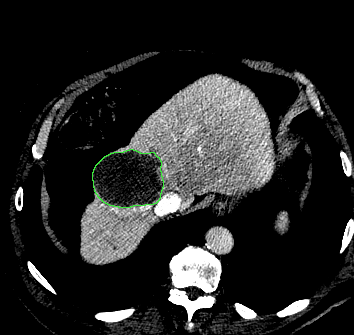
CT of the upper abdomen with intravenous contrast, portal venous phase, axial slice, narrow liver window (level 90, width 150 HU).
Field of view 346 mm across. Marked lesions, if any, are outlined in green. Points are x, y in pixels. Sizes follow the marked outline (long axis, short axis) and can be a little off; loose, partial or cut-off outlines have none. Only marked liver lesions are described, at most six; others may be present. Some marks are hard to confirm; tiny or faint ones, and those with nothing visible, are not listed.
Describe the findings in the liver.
Hypoattenuating mass in the liver, subcapsular, about 70 by 56 mm.
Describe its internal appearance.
It measures about 25 HU against about 100 HU in the liver around it. It is well circumscribed.